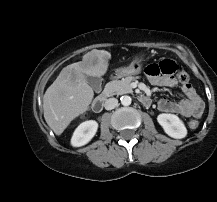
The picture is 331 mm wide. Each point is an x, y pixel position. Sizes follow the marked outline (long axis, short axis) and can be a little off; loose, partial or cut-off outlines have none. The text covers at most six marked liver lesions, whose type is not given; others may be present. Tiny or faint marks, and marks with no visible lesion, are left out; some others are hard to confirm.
Portal venous liver CT, axial image, abdominal window (level 50, width 350 HU).
Hypoattenuating lesion mainly in the right lobe, about 84 x 31 mm overall. Its attenuation is about 70 HU; the adjacent liver is about 90 HU. It could be a cluster of lesions or two adjacent lesions that have merged.